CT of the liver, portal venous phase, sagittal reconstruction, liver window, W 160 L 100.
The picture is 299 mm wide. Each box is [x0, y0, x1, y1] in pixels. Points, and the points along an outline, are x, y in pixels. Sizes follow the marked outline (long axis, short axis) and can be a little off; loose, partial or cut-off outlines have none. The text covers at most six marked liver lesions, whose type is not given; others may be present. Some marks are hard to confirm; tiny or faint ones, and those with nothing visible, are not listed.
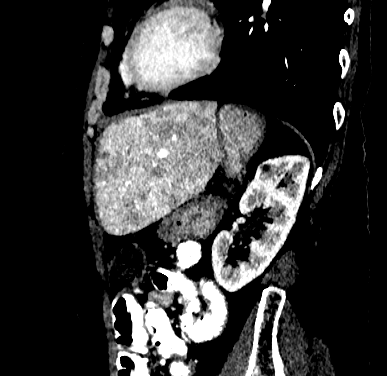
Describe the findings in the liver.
This plane shows at least three marked areas, which belong to at least two liver lesions. (1a) Faintly hypoattenuating part, in the left liver lobe, at (162, 125). (2) Rounded hypoattenuating lesion, 13 x 11 mm, in the left hepatic lobe, within [126, 211, 140, 225]. (1b) 9 x 7 mm hypoattenuating part in the left lobe, within [156, 168, 166, 177].
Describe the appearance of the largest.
Part 1a is hypoattenuating to the liver parenchyma by about 10 HU (115 versus 125 HU). It could be a cluster of lesions or two adjacent lesions that have merged.